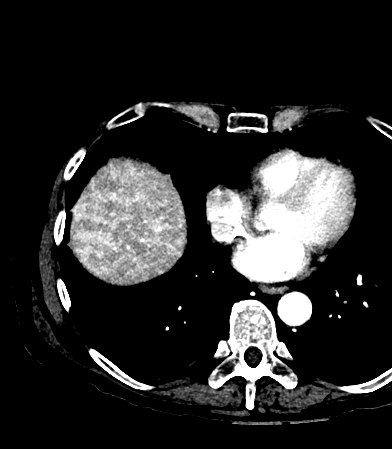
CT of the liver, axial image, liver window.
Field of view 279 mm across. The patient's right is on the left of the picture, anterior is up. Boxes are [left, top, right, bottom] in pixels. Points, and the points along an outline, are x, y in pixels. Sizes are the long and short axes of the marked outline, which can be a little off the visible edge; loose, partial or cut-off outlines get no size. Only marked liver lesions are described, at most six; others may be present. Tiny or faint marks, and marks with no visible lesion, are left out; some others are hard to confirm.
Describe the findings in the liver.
A hypoattenuating lesion is seen in the right liver lobe.
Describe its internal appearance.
Its attenuation is about 110 HU; the adjacent liver is about 140 HU.
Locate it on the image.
It lies at (84, 224).